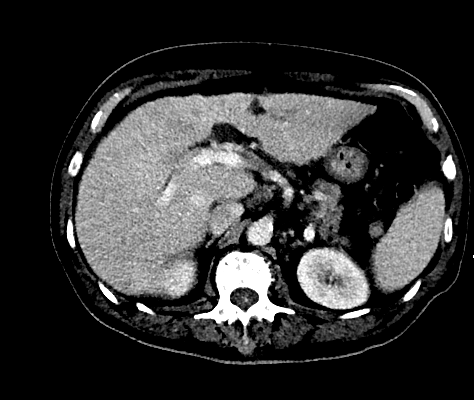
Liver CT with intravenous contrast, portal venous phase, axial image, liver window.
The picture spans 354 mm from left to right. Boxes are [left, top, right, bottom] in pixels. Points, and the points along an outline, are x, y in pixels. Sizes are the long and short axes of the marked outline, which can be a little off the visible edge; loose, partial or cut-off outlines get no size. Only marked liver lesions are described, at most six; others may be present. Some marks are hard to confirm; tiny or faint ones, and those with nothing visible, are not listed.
- Findings: A faintly hypoattenuating focal lesion is seen in the liver. It is larger on the slices above.
- Appearance: It is hypoattenuating to the liver parenchyma by about 15 HU (85 versus 100 HU).
- Position: (174, 157).
- Impression: Faintly hypoattenuating focal lesion in the liver on this slice.